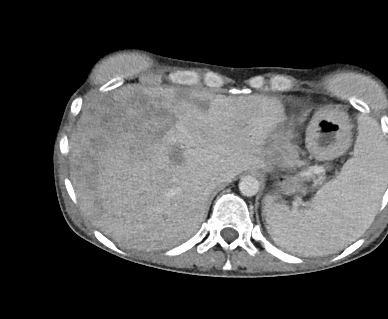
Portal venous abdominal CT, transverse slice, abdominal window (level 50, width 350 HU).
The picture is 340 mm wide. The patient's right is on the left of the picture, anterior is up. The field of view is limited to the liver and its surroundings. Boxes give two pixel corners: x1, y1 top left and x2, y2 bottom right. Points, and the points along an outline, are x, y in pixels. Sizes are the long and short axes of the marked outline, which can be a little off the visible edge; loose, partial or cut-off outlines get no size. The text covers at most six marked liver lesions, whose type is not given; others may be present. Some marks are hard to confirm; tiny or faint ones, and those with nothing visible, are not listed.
There are five marked areas on this slice; they are parts of two liver lesions. (1a) Large hypoattenuating part, mostly in the right hepatic lobe, at (147, 119). (2) 2.0 x 1.6 cm poorly enhancing, hypoattenuating lesion in the liver, within x1=167 y1=144 x2=185 y2=165. (1b) Poorly enhancing, hypoattenuating part, in the liver, at (182, 95). (1c) Hypoattenuating part in the right lobe, at (99, 208). (1d) Hypoattenuating part in the left liver lobe, at (205, 106). Part 1a is hypoattenuating to the liver parenchyma by about 20 HU (65 versus 85 HU). It could be a cluster of lesions or two adjacent lesions that have merged.